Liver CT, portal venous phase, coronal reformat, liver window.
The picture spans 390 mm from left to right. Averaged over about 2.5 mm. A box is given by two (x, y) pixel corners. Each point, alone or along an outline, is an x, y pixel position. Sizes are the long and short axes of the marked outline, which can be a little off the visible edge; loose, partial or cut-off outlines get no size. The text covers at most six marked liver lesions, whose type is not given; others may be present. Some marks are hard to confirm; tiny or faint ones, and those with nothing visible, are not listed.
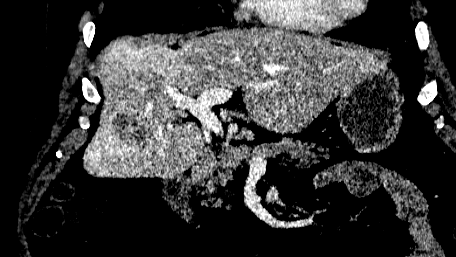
FINDINGS: Hypoattenuating lesion in the right lobe, about 32 by 26 mm. Its attenuation is about 65 HU; the adjacent liver is about 100 HU. Its bounding box is (113, 112)-(148, 143).
IMPRESSION: Hypoattenuating lesion in the right lobe, 3.2 cm on this plane.